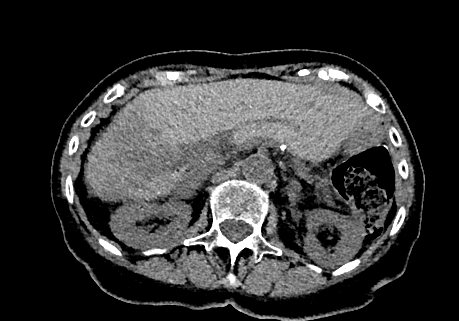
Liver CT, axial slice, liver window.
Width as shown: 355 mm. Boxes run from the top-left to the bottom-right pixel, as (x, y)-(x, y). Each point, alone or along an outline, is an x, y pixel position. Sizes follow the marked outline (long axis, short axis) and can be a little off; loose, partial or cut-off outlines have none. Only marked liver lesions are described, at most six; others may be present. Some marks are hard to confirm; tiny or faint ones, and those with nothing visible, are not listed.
{"findings": "Mass mainly in the right lobe.", "appearance": "It may consist of adjoining lesions.", "position": "(149, 164).", "impression": "Mass mainly in the right lobe on this slice."}